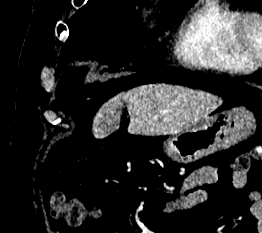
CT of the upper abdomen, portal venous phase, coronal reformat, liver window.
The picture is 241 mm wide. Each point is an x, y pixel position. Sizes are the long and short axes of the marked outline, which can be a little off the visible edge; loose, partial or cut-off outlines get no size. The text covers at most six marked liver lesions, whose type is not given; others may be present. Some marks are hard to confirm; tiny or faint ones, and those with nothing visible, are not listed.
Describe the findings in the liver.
There is a mildly hypoattenuating focal lesion in the right hepatic lobe, subcapsular, measuring about 16 x 14 mm.
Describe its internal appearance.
It is hypoattenuating to the liver parenchyma by about 15 HU (80 versus 95 HU).
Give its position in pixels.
It lies at (107, 126).